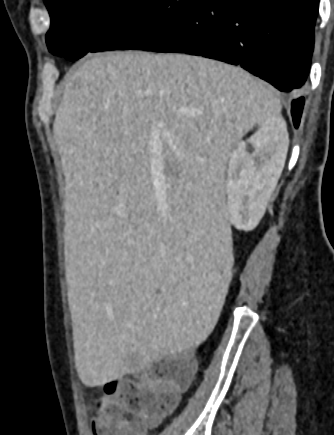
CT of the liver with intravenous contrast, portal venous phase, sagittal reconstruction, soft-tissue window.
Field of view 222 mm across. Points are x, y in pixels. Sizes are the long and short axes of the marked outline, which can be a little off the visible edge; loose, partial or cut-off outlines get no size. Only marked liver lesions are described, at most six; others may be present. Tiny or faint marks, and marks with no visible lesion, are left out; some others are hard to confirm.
- Findings: At least two marked liver lesions are seen on this plane. (1) Round hypoattenuating focal lesion, 13 by 11 mm, in the right lobe, at (132, 359). (2) 13 by 12 mm round hypoattenuating lesion in the right liver lobe, at (172, 168).
- Appearance: Lesion 1 measures about 65 HU against about 95 HU in the liver around it.
- Impression: Multiple liver lesions in the right lobe, up to 1.3 cm here.